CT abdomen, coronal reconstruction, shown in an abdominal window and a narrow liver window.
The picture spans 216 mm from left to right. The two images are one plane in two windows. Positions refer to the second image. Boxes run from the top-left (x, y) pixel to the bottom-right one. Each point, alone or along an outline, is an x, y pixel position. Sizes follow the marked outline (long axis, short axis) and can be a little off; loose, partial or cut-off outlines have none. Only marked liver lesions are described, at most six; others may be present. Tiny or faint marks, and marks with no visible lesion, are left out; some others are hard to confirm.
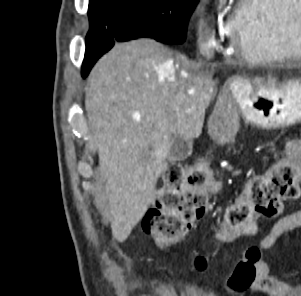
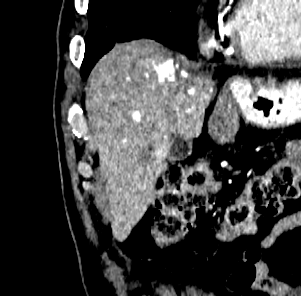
On this image: There are six marked areas on this plane; they are parts of four liver lesions. (1a) Hyperattenuating part, 17 by 16 mm, in the liver, within (156, 61) to (175, 80). (2a) Hypoattenuating part, 11 by 9 mm, in the liver, within (139, 146) to (151, 160). (2b) Hyperattenuating part, in the liver, at (160, 152). (3) Hyperattenuating lesion in the liver, at (136, 115). (4) Hyperattenuating lesion in the left hepatic lobe, at (188, 91). (1b) Hyperattenuating part, in the left hepatic lobe, at (181, 74). Part 1a's attenuation is about 175 HU; the adjacent liver is about 70 HU.
Conclusion: Multiple liver lesions.